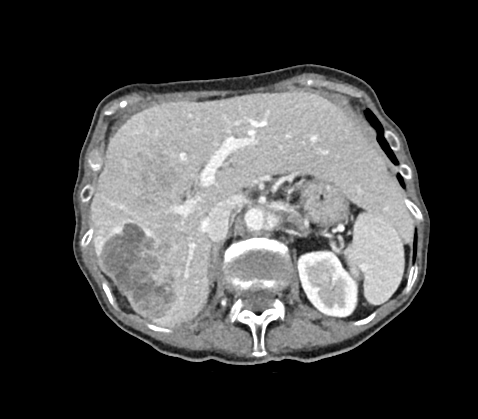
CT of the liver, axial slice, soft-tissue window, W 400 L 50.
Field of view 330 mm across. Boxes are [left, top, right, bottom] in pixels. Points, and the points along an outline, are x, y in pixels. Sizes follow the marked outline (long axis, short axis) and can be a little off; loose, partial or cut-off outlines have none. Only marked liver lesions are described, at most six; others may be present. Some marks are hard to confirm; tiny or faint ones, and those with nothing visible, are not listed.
This slice shows two marked liver lesions. (1) 6.8 x 4.7 cm hypoattenuating mass lesion in the right liver lobe, subcapsular, outline 126,224 138,226 148,237 153,240 157,247 165,245 167,246 162,255 161,268 173,278 175,297 170,306 160,316 153,316 133,304 120,291 112,278 103,268 100,252 105,240 109,235 120,230. (2) Hypoattenuating lesion, mostly in the right hepatic lobe, at (158, 177). It is larger on the slices below. Lesion 1's attenuation is about 65 HU; the adjacent liver is about 140 HU. Its attenuation is heterogeneous, from about 30 to 120 HU.